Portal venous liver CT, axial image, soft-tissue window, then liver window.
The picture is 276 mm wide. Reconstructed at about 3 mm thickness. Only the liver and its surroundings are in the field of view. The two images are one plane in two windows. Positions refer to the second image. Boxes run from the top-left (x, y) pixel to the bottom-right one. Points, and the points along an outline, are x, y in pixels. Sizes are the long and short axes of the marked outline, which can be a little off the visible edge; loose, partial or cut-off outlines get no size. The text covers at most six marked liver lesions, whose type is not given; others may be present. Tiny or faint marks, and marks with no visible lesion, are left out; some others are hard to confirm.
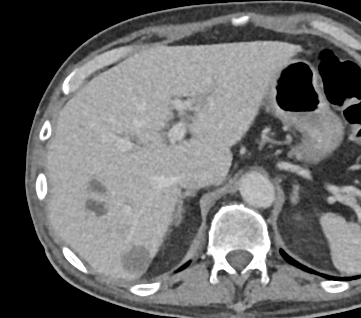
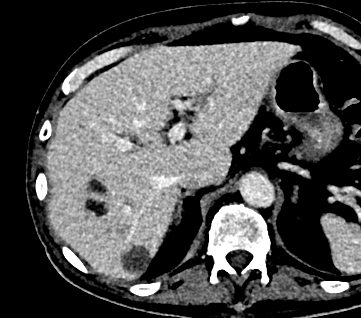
- Findings: Three marked liver lesions are seen on this slice. (1) 23 x 20 mm round poorly enhancing, hypoattenuating lesion in the right liver lobe, toward the back, abutting the liver capsule, outline 133,246 143,246 149,253 149,262 145,269 140,272 130,272 126,270 121,262 121,256 123,253. (2) Hypoattenuating focal lesion, 18 x 11 mm, in the right liver lobe, outline 88,199 93,199 104,203 106,207 106,212 101,215 96,215 92,211 88,210 86,208 86,201. (3) Ovoid hypoattenuating lesion, 15 x 11 mm, in the right lobe, outline 91,179 98,180 105,187 105,191 103,193 90,191 88,189 88,182.
- Appearance: Lesion 1's attenuation is about 45 HU; the adjacent liver is about 105 HU. Its margin is well defined.
- Impression: Three liver lesions in the right lobe, the largest 2.3 cm on this slice. All are hypoattenuating to the liver.